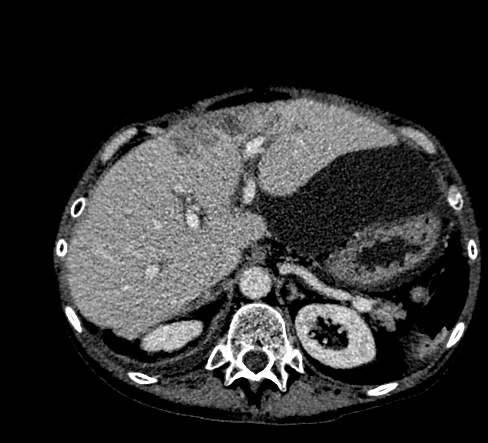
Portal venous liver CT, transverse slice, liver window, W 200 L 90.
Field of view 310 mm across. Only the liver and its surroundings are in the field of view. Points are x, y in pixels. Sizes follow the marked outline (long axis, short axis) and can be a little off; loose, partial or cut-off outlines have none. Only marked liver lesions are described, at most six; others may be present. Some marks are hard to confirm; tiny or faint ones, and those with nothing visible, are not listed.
- Findings: One marked liver lesion appears as at least two separate parts on this slice. (1a) Lobulated hypoattenuating part mostly in the left hepatic lobe, at (191, 134). (1b) Hypoattenuating part, in the left liver lobe, at (276, 117).
- Appearance: Part 1a measures about 80 HU against about 100 HU in the liver around it. Its outline is notched, as when neighboring lesions touch.